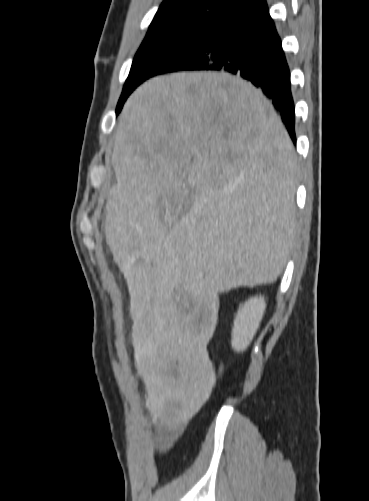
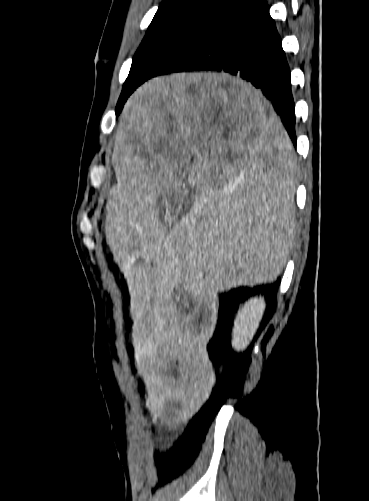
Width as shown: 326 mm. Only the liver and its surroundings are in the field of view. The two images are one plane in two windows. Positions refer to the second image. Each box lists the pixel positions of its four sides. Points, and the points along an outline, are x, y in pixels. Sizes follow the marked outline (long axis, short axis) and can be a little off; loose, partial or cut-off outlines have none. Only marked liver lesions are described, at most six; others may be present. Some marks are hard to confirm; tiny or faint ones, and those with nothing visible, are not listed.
Abdominal CT, sagittal reformatted image, soft-tissue window, then liver window.
This plane shows six marked liver lesions. (1) Large mildly hypoattenuating mass lesion, in the right liver lobe, subcapsular, at (180, 154). (2) Hypoattenuating lesion, 4.7 x 3.7 cm, in the right liver lobe, within left=171, top=285, right=213, bottom=334. (3) Lobulated mildly hypoattenuating mass, in the right hepatic lobe, at (166, 365). (4) Faintly hypoattenuating focal lesion, in the right hepatic lobe, toward the back, at (264, 158). (5) 1.8 x 1.5 cm hypoattenuating lesion in the right liver lobe, within left=165, top=399, right=181, bottom=418. (6) Hypoattenuating lesion in the right liver lobe, at (139, 259). Lesion 1 measures about 65 HU against about 80 HU in the liver around it.